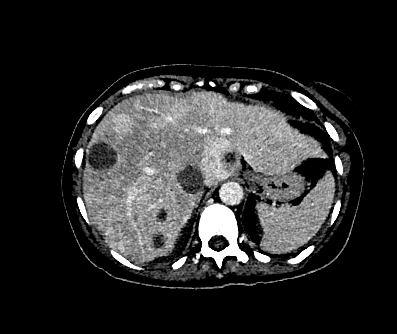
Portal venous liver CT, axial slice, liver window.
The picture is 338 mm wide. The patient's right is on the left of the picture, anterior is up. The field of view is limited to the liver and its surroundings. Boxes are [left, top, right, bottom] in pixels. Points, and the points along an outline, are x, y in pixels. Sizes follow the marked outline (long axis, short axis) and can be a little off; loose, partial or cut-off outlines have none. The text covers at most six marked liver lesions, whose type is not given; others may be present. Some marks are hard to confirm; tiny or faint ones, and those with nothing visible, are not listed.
On this image: This slice shows five marked liver lesions. (1) 2.6 x 2.4 cm rounded hypoattenuating, poorly enhancing lesion in the right liver lobe, outline 98,142 106,143 114,150 116,154 115,163 109,168 95,169 91,167 88,163 87,156 89,149 93,144. (2) 2.5 x 2.2 cm poorly enhancing, hypoattenuating lesion in the liver, outline 186,166 195,167 202,174 203,177 202,188 195,193 185,191 177,180 177,173. (3) Hypoattenuating, poorly enhancing lesion in the liver, at (229, 160). (4) 1.4 x 1.3 cm round hypoattenuating focal lesion in the right lobe, toward the back, outline 155,233 161,233 165,237 165,242 163,246 158,248 154,247 151,242 152,236. (5) Hypoattenuating focal lesion, in the right liver lobe, posteriorly, at (162, 214). This slice passes near its upper end. Lesion 1 is hypoattenuating to the liver parenchyma by about 50 HU (40 versus 90 HU).
Impression: Multiple liver lesions. All are hypoattenuating to the liver.